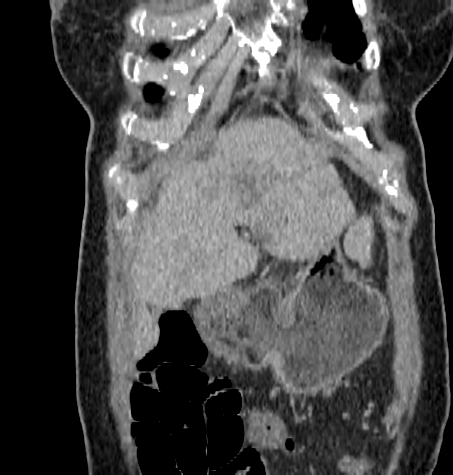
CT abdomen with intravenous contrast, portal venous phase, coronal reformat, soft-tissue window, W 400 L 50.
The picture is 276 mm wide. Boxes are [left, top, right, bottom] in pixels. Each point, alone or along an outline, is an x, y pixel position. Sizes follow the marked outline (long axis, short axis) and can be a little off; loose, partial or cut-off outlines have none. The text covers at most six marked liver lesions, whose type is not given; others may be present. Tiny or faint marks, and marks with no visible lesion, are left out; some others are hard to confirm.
This plane shows at least two marked liver lesions. (1) Hypoattenuating mass, 32 by 23 mm, in the left hepatic lobe, outline 243,161 251,161 255,173 260,174 260,176 264,177 266,180 267,189 264,193 262,206 260,209 257,209 256,212 244,212 243,209 240,209 237,200 232,196 229,189 231,174 237,164 242,164. (2) Hypoattenuating lesion in the left hepatic lobe, at (267, 230). Lesion 1 is hypoattenuating to the liver parenchyma by about 35 HU (60 versus 95 HU).